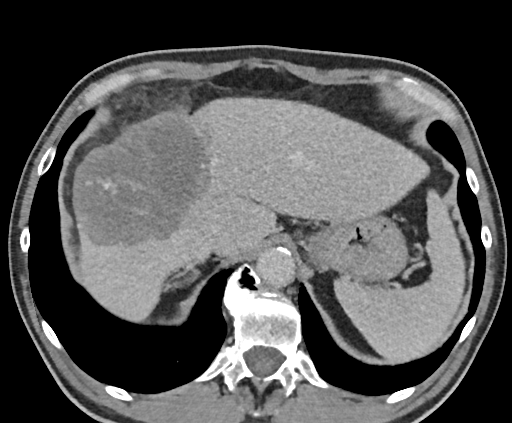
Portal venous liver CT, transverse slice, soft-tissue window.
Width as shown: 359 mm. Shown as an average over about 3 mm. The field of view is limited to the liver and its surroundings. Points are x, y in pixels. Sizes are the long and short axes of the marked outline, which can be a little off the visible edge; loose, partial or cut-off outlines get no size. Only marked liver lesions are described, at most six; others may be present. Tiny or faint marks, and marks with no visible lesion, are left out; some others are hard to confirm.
Description: An ovoid hypoattenuating, poorly enhancing lesion is seen mostly in the right hepatic lobe; it measures about 11.0 x 7.9 cm on this slice. It measures about 40 HU against about 90 HU in the liver around it.
Impression: Ovoid hypoattenuating, poorly enhancing lesion mostly in the right hepatic lobe, 11.0 cm on this slice.